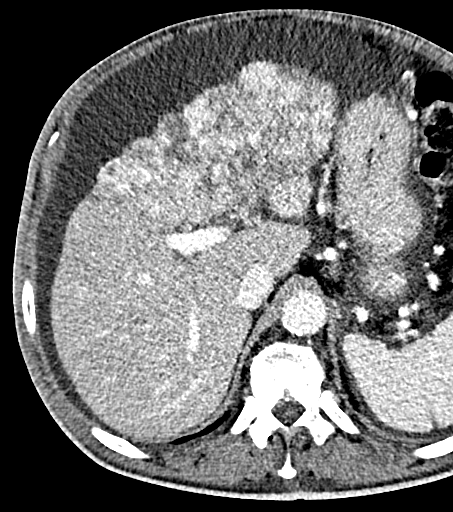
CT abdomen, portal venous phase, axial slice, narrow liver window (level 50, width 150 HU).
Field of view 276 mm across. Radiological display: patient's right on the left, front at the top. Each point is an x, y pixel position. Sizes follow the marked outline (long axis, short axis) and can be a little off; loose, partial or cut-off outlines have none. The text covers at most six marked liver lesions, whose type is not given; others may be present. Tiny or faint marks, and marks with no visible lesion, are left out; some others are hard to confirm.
FINDINGS: There is a large mass lesion with heterogeneous enhancement in the liver. It ranges from about 45 to 110 HU. Location on the image: (264, 138).
IMPRESSION: Large mass lesion with heterogeneous enhancement in the liver on this slice.